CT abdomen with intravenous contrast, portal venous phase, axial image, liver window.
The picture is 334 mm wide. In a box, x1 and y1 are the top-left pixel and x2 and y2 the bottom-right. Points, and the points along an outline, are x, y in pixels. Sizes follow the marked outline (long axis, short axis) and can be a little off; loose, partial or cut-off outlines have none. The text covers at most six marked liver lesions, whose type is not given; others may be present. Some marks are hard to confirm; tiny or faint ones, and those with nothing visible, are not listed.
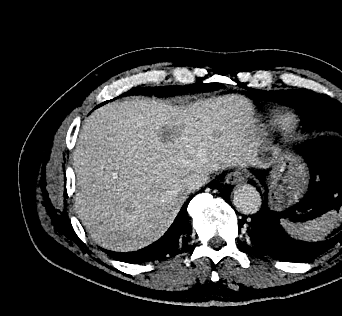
- Findings: This slice shows at least two marked liver lesions. (1) Round hypoattenuating lesion, 2.3 x 2.0 cm, in the liver, outline 166,124 176,125 180,129 180,135 173,142 170,143 163,143 160,141 158,135 160,128 163,125. (2) 2.0 x 1.6 cm hypoattenuating lesion in the left hepatic lobe, outline 262,144 266,145 272,151 272,158 267,163 263,163 257,156 258,147.
- Appearance: Lesion 1 is hypoattenuating to the liver parenchyma by about 25 HU (70 versus 95 HU).
- Impression: Multiple liver lesions, up to 2.3 cm here.